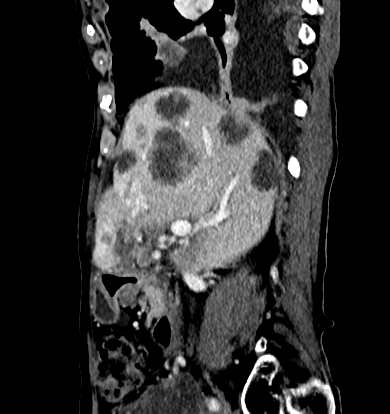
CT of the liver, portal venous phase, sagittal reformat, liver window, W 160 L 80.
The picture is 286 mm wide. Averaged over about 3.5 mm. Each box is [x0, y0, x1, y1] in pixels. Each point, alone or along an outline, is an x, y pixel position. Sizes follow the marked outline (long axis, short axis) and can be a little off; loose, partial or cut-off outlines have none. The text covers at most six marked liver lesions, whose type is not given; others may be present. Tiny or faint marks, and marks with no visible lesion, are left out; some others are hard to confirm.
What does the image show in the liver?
This plane shows six marked areas, which belong to four liver lesions. (1a) Poorly enhancing, hypoattenuating part, 69 by 37 mm overall, in the liver, within [148, 93, 197, 185]. (2a) Ovoid hypoattenuating part in the right hepatic lobe, toward the back, at (265, 174). This plane passes near its edge. (2b) Round hypoattenuating, poorly enhancing part in the right lobe, at (233, 130). Only its margin lies in this plane. (3) Hypoattenuating focal lesion in the liver, at (124, 251). Only its margin lies in this plane. (4) Hypoattenuating, poorly enhancing lesion, 19 by 15 mm, in the liver, within [114, 150, 136, 172]. (1b) Hypoattenuating part, in the liver, at (141, 132).
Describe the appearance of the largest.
Part 1a is hypoattenuating to the liver parenchyma by about 55 HU (50 versus 105 HU). Its outline is notched, as when neighboring lesions touch.